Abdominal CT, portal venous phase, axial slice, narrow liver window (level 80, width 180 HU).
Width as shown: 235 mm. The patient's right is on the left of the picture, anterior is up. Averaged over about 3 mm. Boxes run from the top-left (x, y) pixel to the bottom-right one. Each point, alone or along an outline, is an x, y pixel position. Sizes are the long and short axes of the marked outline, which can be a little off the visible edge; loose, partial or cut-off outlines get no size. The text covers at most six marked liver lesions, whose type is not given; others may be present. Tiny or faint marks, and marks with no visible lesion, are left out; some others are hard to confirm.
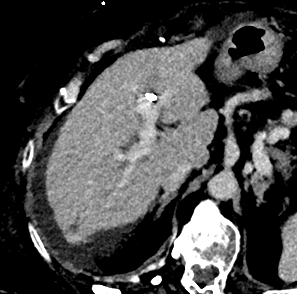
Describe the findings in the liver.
This slice shows a hypoattenuating lesion in the right liver lobe, about 8 mm.
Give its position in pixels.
Its bounding box is (69, 224) to (77, 232).